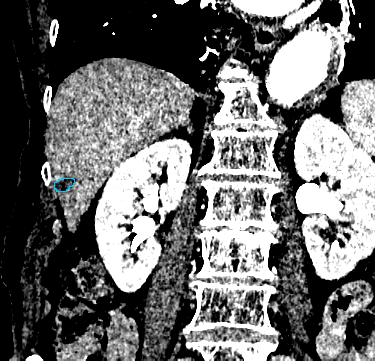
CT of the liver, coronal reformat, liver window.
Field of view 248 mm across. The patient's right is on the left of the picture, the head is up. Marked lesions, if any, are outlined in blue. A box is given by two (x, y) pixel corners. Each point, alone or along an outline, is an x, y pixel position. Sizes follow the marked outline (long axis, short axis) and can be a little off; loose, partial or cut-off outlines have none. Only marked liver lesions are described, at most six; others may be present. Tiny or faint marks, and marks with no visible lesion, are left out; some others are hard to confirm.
Description: Oval hypoattenuating lesion in the right hepatic lobe, about 13 x 8 mm. Its attenuation is about 35 HU; the adjacent liver is about 95 HU. It is well defined.
Summary: Oval hypoattenuating lesion in the right hepatic lobe, up to 1.3 cm here.